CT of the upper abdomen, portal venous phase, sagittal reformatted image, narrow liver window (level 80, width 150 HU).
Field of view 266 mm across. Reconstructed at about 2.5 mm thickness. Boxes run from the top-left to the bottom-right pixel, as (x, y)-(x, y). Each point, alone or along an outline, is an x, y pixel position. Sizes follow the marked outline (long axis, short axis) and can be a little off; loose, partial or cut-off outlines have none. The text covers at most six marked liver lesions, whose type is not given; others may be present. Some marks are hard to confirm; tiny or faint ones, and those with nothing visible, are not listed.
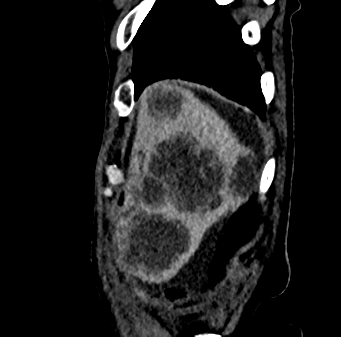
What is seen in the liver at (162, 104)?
Rounded poorly enhancing, hypoattenuating mass lesion in the right hepatic lobe, about 31 by 28 mm. It measures about 45 HU against about 80 HU in the liver around it.
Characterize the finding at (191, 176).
Large poorly enhancing, hypoattenuating lesion in the right lobe. It is hypoattenuating to the liver parenchyma by about 45 HU (35 versus 80 HU). Its outline is notched, as when neighboring lesions touch.